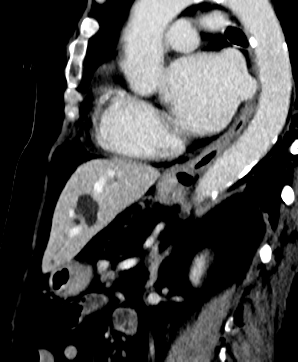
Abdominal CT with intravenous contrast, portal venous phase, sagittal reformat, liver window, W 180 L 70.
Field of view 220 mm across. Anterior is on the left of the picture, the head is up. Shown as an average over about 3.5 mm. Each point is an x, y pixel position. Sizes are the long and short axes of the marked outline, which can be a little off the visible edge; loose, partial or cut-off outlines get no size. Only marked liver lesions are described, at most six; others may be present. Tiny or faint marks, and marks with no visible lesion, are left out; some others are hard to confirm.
Findings: Two focal liver lesions are marked on this plane. (1) 24 by 18 mm ovoid hypoattenuating lesion in the left lobe, at (87, 208). (2) Hypoattenuating focal lesion, 3 mm, in the left lobe, at (52, 261). Lesion 2 is too small to characterize. Lesion 1 is hypoattenuating to the liver parenchyma by about 75 HU (15 versus 90 HU). It is well circumscribed.
Conclusion: Two liver lesions in the left lobe, the largest 2.4 cm on this plane.